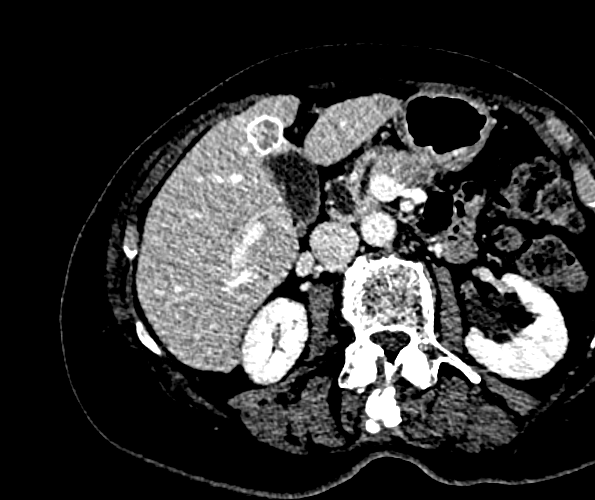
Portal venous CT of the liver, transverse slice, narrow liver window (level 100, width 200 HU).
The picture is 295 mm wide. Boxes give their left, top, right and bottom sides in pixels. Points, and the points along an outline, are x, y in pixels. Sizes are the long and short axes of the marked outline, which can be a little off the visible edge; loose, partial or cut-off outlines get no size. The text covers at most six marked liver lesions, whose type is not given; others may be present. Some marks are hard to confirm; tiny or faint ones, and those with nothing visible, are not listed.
{"findings": "Almost isoattenuating lesion in the liver.", "appearance": "It measures about 125 HU against about 130 HU in the liver around it.", "position": "(265, 134).", "impression": "Almost isoattenuating lesion in the liver."}